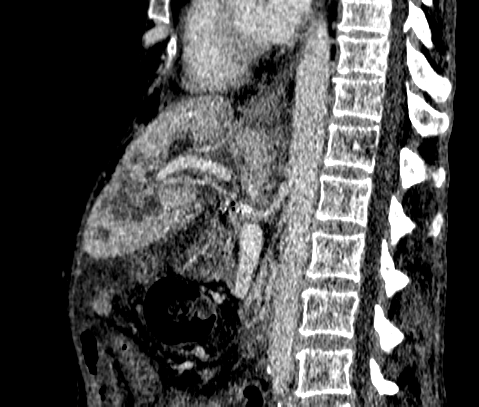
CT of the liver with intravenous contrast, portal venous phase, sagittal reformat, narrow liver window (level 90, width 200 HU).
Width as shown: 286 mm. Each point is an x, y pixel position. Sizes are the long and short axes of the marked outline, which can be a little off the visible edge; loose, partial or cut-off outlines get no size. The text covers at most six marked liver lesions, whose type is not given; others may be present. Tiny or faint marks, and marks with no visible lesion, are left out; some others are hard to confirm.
- Findings: This plane shows at least two marked liver lesions. (1) Hypoattenuating lesion, 44 by 34 mm, in the left hepatic lobe, abutting the liver capsule, at (130, 194). (2) Hypoattenuating lesion, in the left hepatic lobe, at (101, 234).
- Appearance: Lesion 1's attenuation is about 65 HU; the adjacent liver is about 100 HU. It is partially enhancing, ranging from about 35 to 105 HU.
- Impression: Multiple liver lesions in the left lobe, up to 4.4 cm here.